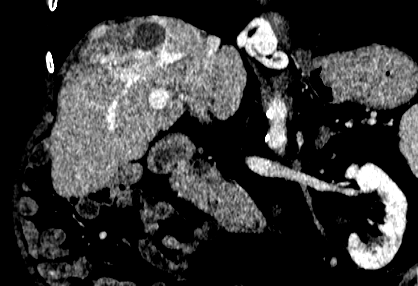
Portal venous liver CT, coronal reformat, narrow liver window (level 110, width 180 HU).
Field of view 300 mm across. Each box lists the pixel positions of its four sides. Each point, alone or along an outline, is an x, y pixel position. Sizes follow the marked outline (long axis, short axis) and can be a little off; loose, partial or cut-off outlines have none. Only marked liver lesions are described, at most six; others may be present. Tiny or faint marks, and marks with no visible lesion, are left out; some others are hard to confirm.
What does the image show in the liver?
Hypoattenuating mass in the right hepatic lobe.
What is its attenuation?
Its attenuation is about 70 HU; the adjacent liver is about 120 HU. It shows heterogeneous contrast enhancement, from about 45 to 105 HU. It could be a cluster of lesions or two adjacent lesions that have merged.
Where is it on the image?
It lies at (147, 35).